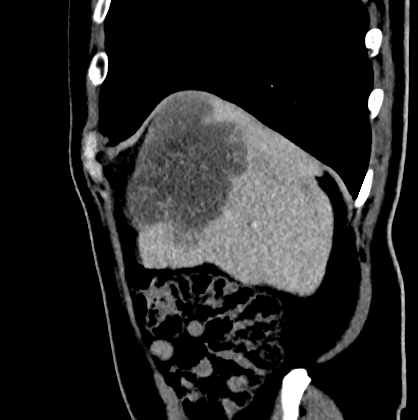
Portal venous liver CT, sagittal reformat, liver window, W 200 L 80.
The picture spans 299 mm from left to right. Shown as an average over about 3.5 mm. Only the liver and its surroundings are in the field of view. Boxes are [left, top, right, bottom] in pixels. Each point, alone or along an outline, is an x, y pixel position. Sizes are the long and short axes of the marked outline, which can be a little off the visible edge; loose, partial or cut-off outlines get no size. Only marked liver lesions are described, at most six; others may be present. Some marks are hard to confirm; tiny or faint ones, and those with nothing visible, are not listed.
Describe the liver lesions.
Hypoattenuating, poorly enhancing mass in the right hepatic lobe, subcapsular, about 111 x 76 mm.
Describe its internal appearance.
It measures about 45 HU against about 100 HU in the liver around it.
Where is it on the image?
Its bounding box is [128, 91, 246, 245].